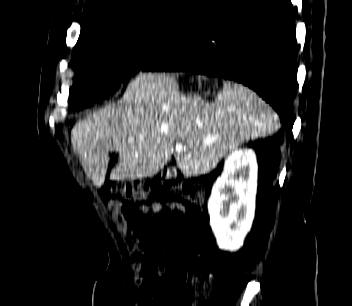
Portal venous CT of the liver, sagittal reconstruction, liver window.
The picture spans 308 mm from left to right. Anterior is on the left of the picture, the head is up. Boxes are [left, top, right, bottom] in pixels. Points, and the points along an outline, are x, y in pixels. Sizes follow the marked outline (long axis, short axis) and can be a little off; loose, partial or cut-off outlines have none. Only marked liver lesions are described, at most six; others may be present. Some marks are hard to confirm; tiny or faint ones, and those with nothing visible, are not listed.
- Findings: A hypoattenuating mass lesion is seen in the right hepatic lobe; it measures about 4.1 x 2.6 cm on this plane.
- Appearance: It is hypoattenuating to the liver parenchyma by about 75 HU (40 versus 115 HU). It enhances only in part. It is well defined.
- Position: Its bounding box is [178, 71, 223, 102].
- Impression: Hypoattenuating mass lesion, 4.1 cm, in the right hepatic lobe.